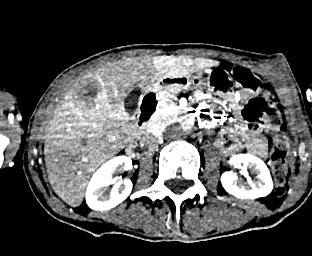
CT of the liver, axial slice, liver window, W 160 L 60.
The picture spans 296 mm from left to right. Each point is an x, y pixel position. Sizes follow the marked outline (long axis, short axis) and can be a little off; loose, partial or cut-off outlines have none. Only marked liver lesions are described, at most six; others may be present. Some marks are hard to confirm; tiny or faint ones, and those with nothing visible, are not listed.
{"findings": "This slice shows a hypoattenuating lesion in the right liver lobe, about 28 x 22 mm.", "appearance": "It is hypoattenuating to the liver parenchyma by about 35 HU (60 versus 95 HU).", "impression": "Hypoattenuating lesion, 2.8 cm, in the right liver lobe."}